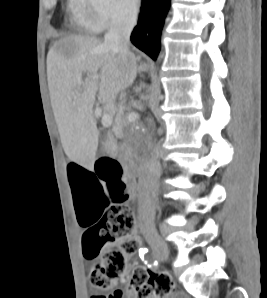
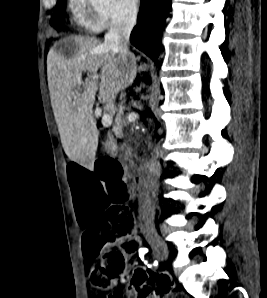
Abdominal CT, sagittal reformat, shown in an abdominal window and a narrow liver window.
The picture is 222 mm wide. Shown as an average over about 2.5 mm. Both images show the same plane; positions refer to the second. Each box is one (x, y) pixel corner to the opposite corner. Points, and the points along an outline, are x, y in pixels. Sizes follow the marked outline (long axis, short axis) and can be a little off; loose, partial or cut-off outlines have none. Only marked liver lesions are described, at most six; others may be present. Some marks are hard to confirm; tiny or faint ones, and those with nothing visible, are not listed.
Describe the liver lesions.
A hypoattenuating lesion is seen in the left hepatic lobe; it measures about 2.0 x 1.8 cm on this plane.
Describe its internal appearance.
It measures about 65 HU against about 100 HU in the liver around it.
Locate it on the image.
Position: (54, 36) to (78, 58).